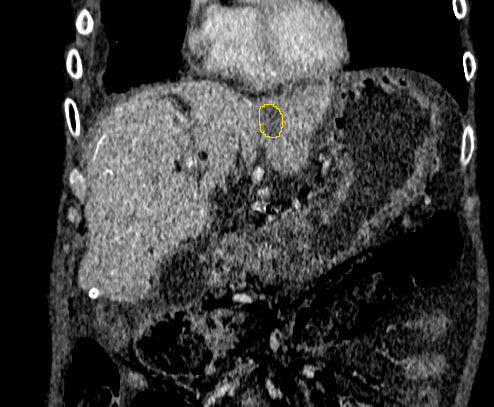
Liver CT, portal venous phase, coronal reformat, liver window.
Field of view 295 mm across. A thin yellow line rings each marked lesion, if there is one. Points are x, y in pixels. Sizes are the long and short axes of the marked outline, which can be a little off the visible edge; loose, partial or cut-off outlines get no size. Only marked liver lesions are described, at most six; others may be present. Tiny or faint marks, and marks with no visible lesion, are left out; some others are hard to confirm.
On this image: An oval hypoattenuating lesion is seen in the left lobe; it measures about 2.0 x 1.4 cm on this plane. It measures about 65 HU against about 95 HU in the liver around it.
IMPRESSION: Oval hypoattenuating lesion, 2.0 cm, in the left lobe.